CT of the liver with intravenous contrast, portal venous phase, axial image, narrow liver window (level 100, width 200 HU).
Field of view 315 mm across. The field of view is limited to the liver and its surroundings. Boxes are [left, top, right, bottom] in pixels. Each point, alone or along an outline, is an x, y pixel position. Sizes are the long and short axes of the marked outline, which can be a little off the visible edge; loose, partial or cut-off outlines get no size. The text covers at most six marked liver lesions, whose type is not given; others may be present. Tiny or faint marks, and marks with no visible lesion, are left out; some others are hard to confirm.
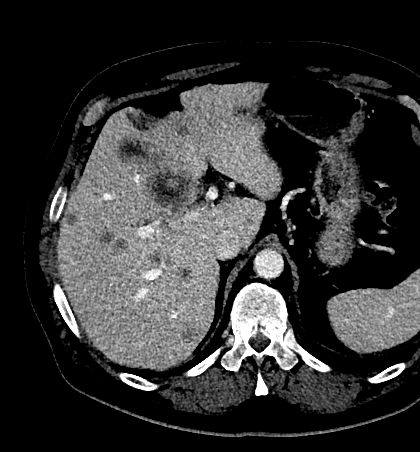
- Findings: This slice shows eight marked areas, which belong to seven liver lesions. (1a) Hypoattenuating part, 70 by 36 mm overall, in the liver, outline 125,138 134,138 146,143 152,149 162,150 168,163 173,168 182,168 191,174 195,181 195,192 192,199 181,211 171,215 162,215 149,199 145,191 144,175 138,165 133,162 124,161 118,155 119,144. (2) Round hypoattenuating focal lesion, 11 by 9 mm, in the right liver lobe, within [100, 231, 113, 242]. (3) 9 mm hypoattenuating focal lesion in the right lobe, within [66, 214, 77, 223]. (4) Hypoattenuating lesion, 9 mm, in the right hepatic lobe, within [115, 239, 125, 249]. (1b) Hypoattenuating part, 8 mm, in the liver, within [177, 125, 187, 135]. (5) 8 mm hypoattenuating lesion in the right hepatic lobe, within [180, 269, 189, 278]. At this size, lesion 3 is too small to characterize.
- Appearance: Part 1a's attenuation is about 70 HU; the adjacent liver is about 105 HU. It enhances only in part, measuring from about 30 to 100 HU. Its outline is notched, as when neighboring lesions touch.
- Impression: Multiple liver lesions, up to 7.0 cm here. All are hypoattenuating to the liver.